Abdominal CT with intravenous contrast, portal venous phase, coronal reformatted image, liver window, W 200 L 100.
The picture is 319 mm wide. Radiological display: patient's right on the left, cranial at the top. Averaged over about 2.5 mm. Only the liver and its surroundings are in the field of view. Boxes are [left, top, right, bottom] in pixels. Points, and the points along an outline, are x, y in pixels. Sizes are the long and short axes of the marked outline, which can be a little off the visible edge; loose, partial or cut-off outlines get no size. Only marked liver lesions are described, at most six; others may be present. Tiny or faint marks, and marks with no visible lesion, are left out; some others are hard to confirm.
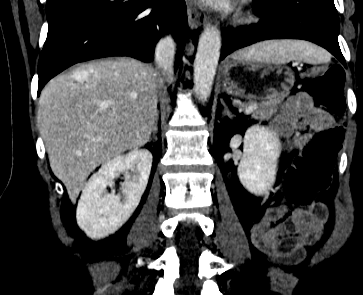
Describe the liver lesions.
There is an oval hyperattenuating focal lesion in the right liver lobe, measuring about 13 by 9 mm.
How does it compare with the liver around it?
Its attenuation is about 160 HU; the adjacent liver is about 120 HU.
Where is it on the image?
Position: [74, 72, 88, 81].